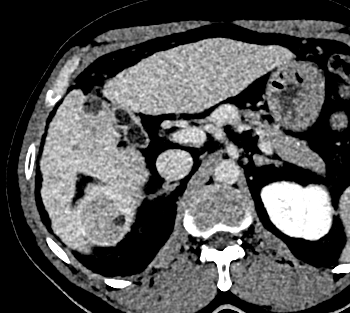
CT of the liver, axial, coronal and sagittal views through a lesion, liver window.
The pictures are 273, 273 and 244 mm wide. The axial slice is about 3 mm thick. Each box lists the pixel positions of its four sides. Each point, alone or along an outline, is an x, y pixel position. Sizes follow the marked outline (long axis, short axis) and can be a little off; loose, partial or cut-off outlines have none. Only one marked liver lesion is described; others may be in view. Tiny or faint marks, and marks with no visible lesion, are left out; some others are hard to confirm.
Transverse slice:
Hypoattenuating mass in the right hepatic lobe, posteriorly, about 37 by 29 mm. It is hypoattenuating to the liver parenchyma by about 20 HU (95 versus 115 HU). Its attenuation is heterogeneous, from about 40 to 115 HU. It lies within left=84, top=196, right=125, bottom=241.
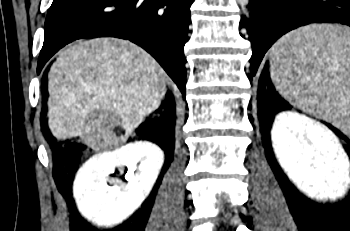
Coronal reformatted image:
33 by 31 mm. Position: left=84, top=108, right=125, bottom=147.
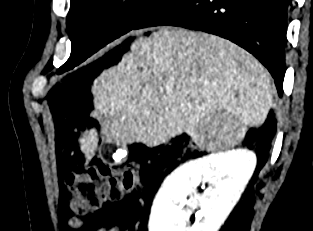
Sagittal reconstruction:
35 by 31 mm. Location on the image: left=196, top=109, right=241, bottom=148.
Conclusion: The lesion has a longest axial diameter of 37 mm over all slices, spans 32 mm from top to bottom and holds about 17 mL.